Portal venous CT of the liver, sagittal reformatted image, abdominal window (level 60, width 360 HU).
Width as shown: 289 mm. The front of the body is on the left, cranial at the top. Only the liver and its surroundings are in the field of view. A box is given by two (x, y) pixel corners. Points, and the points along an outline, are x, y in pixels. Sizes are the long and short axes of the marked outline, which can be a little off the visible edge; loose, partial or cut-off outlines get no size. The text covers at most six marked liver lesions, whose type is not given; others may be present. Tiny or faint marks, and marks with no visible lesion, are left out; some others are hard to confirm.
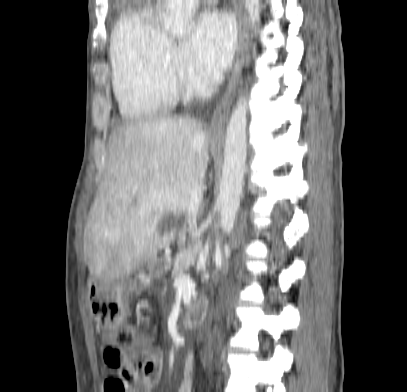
On this image: There is a lobulated hypoattenuating lesion in the liver. It measures about 75 HU against about 150 HU in the liver around it. It enhances unevenly, from about 45 to 140 HU. It could be a cluster of lesions or two adjacent lesions that have merged. Location on the image: (167, 223).
IMPRESSION: Lobulated hypoattenuating lesion in the liver.